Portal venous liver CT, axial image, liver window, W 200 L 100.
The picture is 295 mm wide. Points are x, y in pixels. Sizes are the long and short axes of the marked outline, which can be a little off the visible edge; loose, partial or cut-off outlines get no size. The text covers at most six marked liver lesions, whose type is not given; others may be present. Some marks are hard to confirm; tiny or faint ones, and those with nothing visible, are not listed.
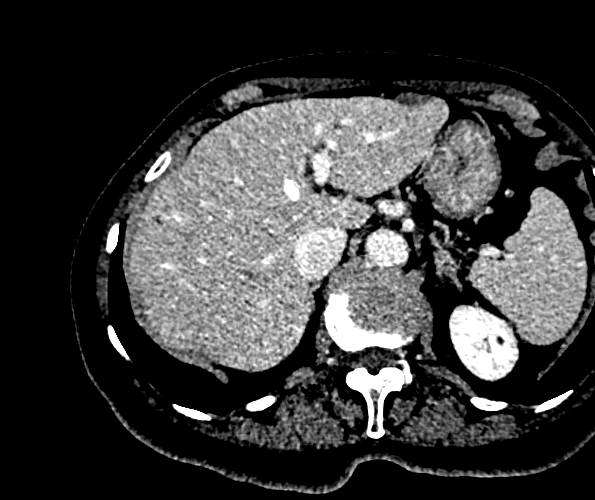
Findings: An ovoid hypoattenuating, poorly enhancing lesion is seen in the left liver lobe, abutting the liver capsule; it measures about 14 by 9 mm on this slice. Its attenuation is about 55 HU; the adjacent liver is about 130 HU. Location on the image: (412, 101).
IMPRESSION: Ovoid hypoattenuating, poorly enhancing lesion in the left liver lobe, up to 1.4 cm here.